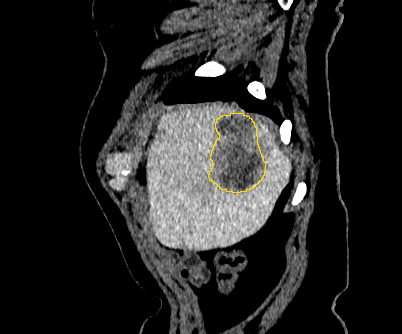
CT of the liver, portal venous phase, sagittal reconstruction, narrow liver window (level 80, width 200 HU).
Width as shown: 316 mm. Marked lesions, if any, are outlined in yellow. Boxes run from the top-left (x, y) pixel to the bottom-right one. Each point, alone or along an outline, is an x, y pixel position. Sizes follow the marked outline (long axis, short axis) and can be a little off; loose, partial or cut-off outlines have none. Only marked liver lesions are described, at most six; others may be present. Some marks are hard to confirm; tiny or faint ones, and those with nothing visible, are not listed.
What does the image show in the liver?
There is a hypoattenuating mass in the right liver lobe, measuring about 62 by 42 mm.
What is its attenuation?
It measures about 55 HU against about 110 HU in the liver around it. It enhances only in part, measuring from about 25 to 85 HU.